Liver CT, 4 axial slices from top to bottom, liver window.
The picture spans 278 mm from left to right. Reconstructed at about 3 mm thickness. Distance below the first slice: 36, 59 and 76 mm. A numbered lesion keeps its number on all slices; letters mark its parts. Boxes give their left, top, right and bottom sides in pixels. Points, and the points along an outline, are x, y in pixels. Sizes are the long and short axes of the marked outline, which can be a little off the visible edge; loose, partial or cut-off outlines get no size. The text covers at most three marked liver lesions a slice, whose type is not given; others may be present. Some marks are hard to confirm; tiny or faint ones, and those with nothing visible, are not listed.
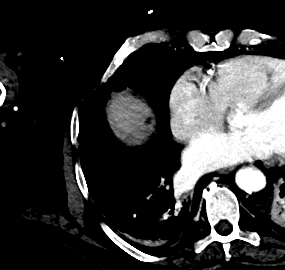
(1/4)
(1) Ovoid hypoattenuating focal lesion in the right hepatic lobe, about 10 x 7 mm. It is hypoattenuating to the liver parenchyma by about 55 HU (35 versus 90 HU). Location on the image: left=144, top=116, right=152, bottom=124.
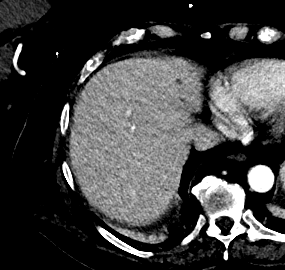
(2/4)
(2) Hypoattenuating focal lesion in the liver, about 6 x 4 mm. At this size it is too small to characterize. It lies within left=176, top=79, right=180, bottom=83.
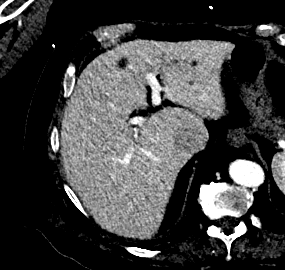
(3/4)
Three focal liver lesions are marked on this slice. (3) Rounded hypoattenuating focal lesion in the right hepatic lobe, anteriorly, at (122, 63). This slice passes near its upper end. (4) Hypoattenuating lesion, 7 mm, in the left lobe, within left=191, top=60, right=196, bottom=66. (5) Hypoattenuating lesion, in the left liver lobe, at (191, 82). It is larger on the slices above. Lesion 4 is too small to characterize. Lesion 3 is hypoattenuating to the liver parenchyma by about 90 HU (25 versus 115 HU). It is well circumscribed.
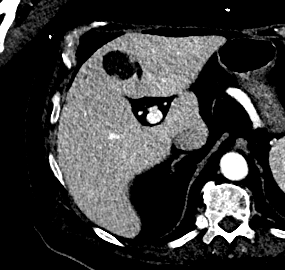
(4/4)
(3) This slice shows an oval hypoattenuating lesion mainly in the right lobe, about 34 x 25 mm. It is well circumscribed. Location on the image: left=103, top=51, right=134, bottom=79.
Impression: Five marked liver lesions are seen on these slices in both lobes. The largest is 3.1 x 2.8 x 3.4 cm in extent (transverse x anteroposterior x craniocaudal), about 12 mL.